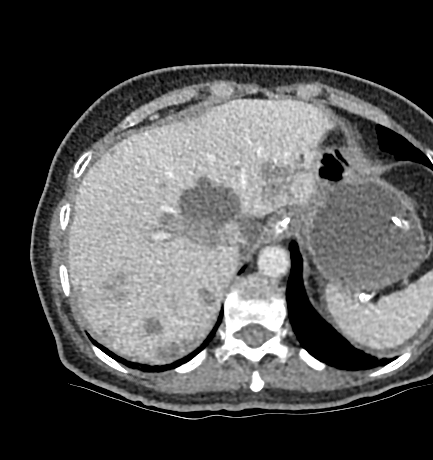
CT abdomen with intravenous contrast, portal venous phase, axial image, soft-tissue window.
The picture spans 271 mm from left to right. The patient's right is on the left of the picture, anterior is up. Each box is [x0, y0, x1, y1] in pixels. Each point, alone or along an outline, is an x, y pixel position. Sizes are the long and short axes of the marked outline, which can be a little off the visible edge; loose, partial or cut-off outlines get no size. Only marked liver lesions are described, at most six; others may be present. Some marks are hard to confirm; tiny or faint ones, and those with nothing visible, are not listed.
This slice shows six marked liver lesions. (1) 51 x 46 mm hypoattenuating mass in the liver, within [160, 178, 239, 250]. (2) 23 x 18 mm oval hypoattenuating lesion mainly in the left lobe, within [261, 162, 289, 198]. (3) Rounded hypoattenuating lesion, 19 x 16 mm, in the right liver lobe, within [103, 272, 128, 301]. (4) 12 x 10 mm rounded hypoattenuating lesion in the right liver lobe, posteriorly, within [143, 318, 161, 334]. (5) Poorly enhancing, hypoattenuating lesion, 14 x 9 mm, in the right hepatic lobe, toward the back, subcapsular, within [159, 344, 179, 359]. (6) Hypoattenuating focal lesion, 12 x 8 mm, in the liver, within [200, 289, 215, 304]. Lesion 1 is hypoattenuating to the liver parenchyma by about 95 HU (35 versus 130 HU). It enhances only in part, measuring from about 0 to 85 HU.